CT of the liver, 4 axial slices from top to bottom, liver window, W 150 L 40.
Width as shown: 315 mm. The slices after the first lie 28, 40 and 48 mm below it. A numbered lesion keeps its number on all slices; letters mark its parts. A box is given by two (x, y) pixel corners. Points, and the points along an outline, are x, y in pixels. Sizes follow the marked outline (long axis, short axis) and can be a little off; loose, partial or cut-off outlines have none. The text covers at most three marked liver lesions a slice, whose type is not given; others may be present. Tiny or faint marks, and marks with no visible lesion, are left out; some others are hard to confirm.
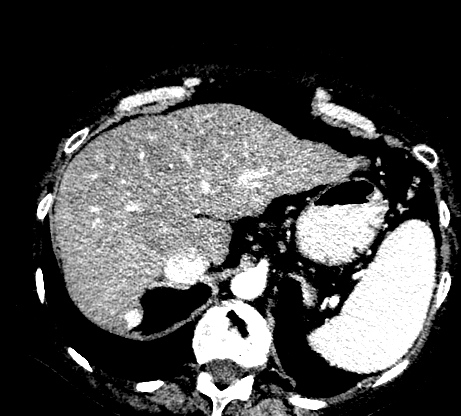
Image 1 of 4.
(1) There is a hyperattenuating focal lesion in the right lobe, toward the back, subcapsular, measuring about 9 mm. At this size it is too small to characterize. Its bounding box is (127, 312)-(139, 324).
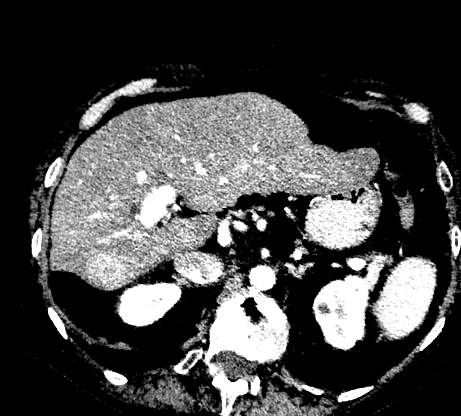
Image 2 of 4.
(2) A hyperattenuating lesion is seen in the right hepatic lobe, posteriorly. It is hyperattenuating to the liver parenchyma by about 30 HU (85 versus 55 HU). It lies at (106, 270).
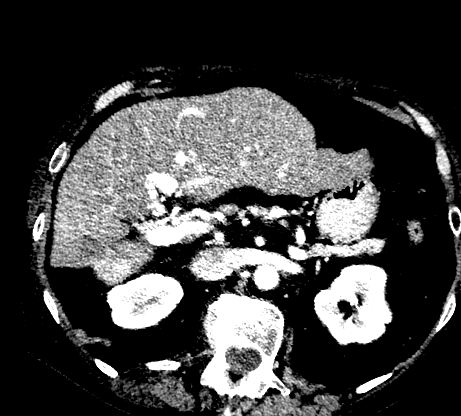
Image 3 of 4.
(2) There is a hyperattenuating focal lesion in the right hepatic lobe, toward the back. It measures about 90 HU against about 55 HU in the liver around it. It lies at (113, 273).
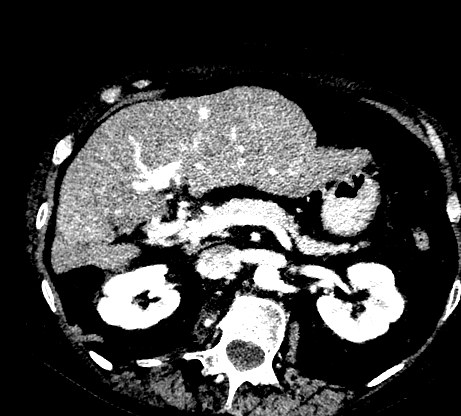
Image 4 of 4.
(3) There is a hyperattenuating focal lesion in the left hepatic lobe, measuring about 8 mm. It lies within (198, 107)-(208, 117).
IMPRESSION: The scan holds three marked liver lesions in both lobes.